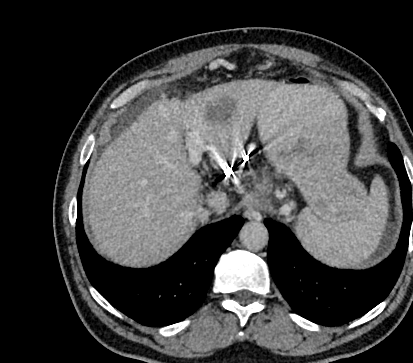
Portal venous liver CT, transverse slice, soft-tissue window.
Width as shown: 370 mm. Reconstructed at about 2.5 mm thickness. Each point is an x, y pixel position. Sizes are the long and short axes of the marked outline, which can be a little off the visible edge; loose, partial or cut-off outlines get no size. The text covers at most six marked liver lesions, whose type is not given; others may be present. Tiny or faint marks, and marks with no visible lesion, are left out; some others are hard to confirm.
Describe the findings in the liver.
A hypoattenuating, poorly enhancing mass is seen in the liver; it measures about 31 by 25 mm on this slice.
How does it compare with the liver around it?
Its attenuation is about 35 HU; the adjacent liver is about 90 HU.